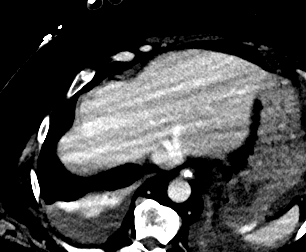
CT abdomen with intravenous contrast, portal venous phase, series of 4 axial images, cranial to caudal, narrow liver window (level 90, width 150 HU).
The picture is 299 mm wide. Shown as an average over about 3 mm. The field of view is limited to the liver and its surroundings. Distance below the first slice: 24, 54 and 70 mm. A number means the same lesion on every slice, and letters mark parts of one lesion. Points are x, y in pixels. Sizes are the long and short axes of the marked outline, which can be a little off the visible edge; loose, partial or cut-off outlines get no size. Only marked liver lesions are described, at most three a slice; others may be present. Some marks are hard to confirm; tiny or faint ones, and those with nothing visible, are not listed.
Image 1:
(1) A hypoattenuating focal lesion is seen in the liver. Its attenuation is about 100 HU; the adjacent liver is about 125 HU. It lies at (92, 97).
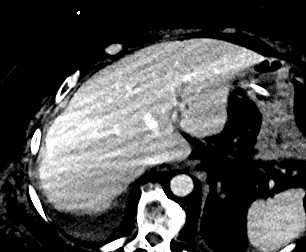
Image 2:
No marked lesion here. The liver measures about 115 HU.
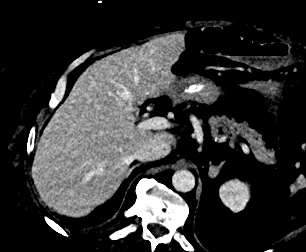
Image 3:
No focal liver lesion is marked on this slice. The liver measures about 100 HU.
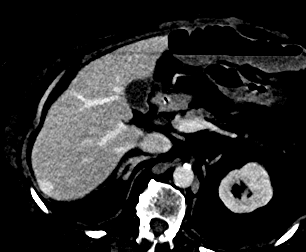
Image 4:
(2) Ovoid hyperattenuating focal lesion in the right hepatic lobe, posteriorly, about 17 by 11 mm. Its attenuation is about 135 HU; the adjacent liver is about 100 HU.
Impression: The scan holds two marked liver lesions. The largest has a longest axial diameter of 17 mm over all slices, spans 9 mm from top to bottom and holds about 0.98 mL.